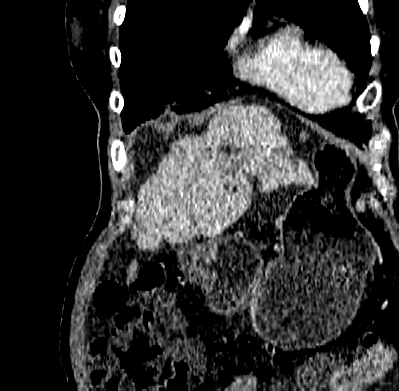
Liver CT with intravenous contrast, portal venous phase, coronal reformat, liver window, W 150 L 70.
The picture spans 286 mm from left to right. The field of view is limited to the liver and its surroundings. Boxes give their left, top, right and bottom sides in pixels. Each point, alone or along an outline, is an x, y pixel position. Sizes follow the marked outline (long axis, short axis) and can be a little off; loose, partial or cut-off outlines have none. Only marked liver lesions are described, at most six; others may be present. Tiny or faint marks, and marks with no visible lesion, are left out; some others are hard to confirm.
Findings: There is a hypoattenuating lesion in the left lobe. It is hypoattenuating to the liver parenchyma by about 25 HU (65 versus 90 HU). It enhances only in part, measuring from about 25 to 95 HU. It lies at (234, 160).
IMPRESSION: Hypoattenuating lesion in the left lobe on this plane.